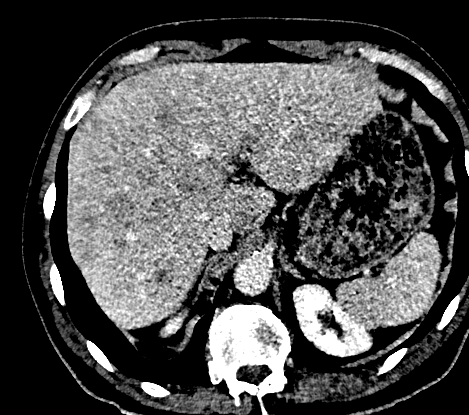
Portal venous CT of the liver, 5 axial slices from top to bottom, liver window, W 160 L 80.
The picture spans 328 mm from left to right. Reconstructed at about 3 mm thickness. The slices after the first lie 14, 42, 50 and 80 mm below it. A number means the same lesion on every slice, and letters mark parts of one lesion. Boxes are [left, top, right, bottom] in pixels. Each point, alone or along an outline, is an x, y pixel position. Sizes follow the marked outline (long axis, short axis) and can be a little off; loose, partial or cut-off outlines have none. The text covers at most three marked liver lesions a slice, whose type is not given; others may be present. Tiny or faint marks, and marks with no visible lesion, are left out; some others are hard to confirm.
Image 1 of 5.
This slice shows at least six marked areas, which belong to at least three liver lesions. (1a) Faintly hypoattenuating part, mostly in the right hepatic lobe, at (121, 209). (1b) Hypoattenuating part in the liver, at (187, 188). (2) 1.6 x 1.5 cm round hypoattenuating lesion in the liver, within [156, 105, 177, 127]. Part 1a measures about 85 HU against about 100 HU in the liver around it.
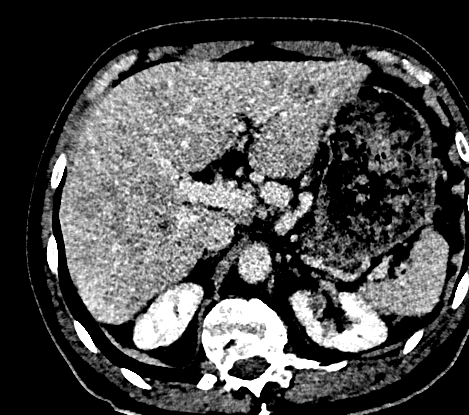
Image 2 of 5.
This slice shows at least six marked liver lesions. (1) Large slightly hypoattenuating mass lesion, mostly in the right hepatic lobe, at (137, 224). (2) Mildly hypoattenuating lesion, in the liver, at (166, 108). (3) Hypoattenuating focal lesion, in the left lobe, at (294, 162). Lesion 1 is hypoattenuating to the liver parenchyma by about 15 HU (85 versus 100 HU). Its outline is notched, as when neighboring lesions touch.
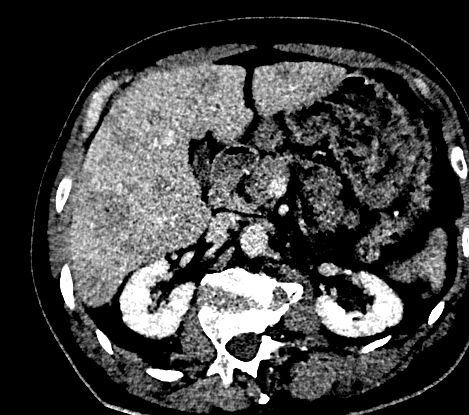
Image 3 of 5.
At least seven marked liver lesions are seen on this slice. (1) 5.0 x 3.0 cm mildly hypoattenuating lesion in the right hepatic lobe, within [79, 191, 134, 252]. (4) Mildly hypoattenuating lesion in the right lobe, at (97, 281). (2) 2.2 x 1.8 cm rounded slightly hypoattenuating lesion in the left lobe, within [189, 70, 219, 95]. Lesion 1 measures about 85 HU against about 100 HU in the liver around it.
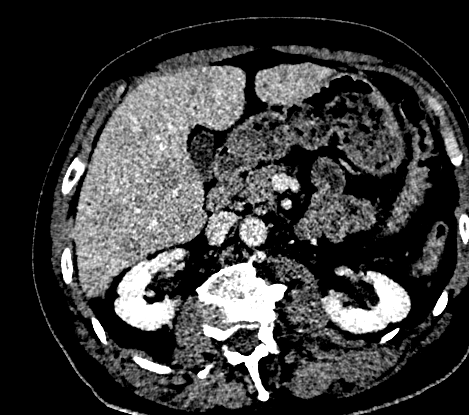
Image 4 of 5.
There are at least four marked areas on this slice; they are parts of at least three liver lesions. (1a) Faintly hypoattenuating part, in the right liver lobe, at (110, 215). This slice passes near its lower end. (5) Hypoattenuating lesion, 2.0 x 1.9 cm, in the liver, within [153, 162, 179, 190]. (4) Mildly hypoattenuating focal lesion in the right lobe, at (93, 278). It is larger on the slices above. Part 1a measures about 90 HU against about 105 HU in the liver around it.
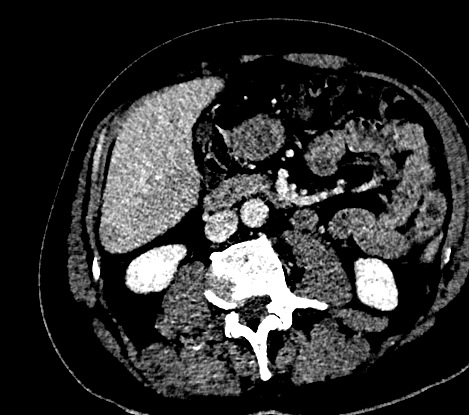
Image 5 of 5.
(6) This slice shows a slightly hypoattenuating mass in the liver. Its attenuation is about 90 HU; the adjacent liver is about 100 HU. Position: (173, 192).
Conclusion: More than 15 liver lesions are marked in the scan in both lobes.